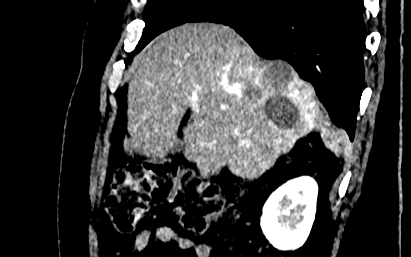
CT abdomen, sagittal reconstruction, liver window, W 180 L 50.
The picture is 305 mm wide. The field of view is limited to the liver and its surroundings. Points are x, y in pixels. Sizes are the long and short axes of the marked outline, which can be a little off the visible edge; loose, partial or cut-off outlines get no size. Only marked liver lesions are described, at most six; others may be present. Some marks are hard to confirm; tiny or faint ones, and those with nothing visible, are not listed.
{"findings": "This plane shows three marked areas, which belong to two liver lesions. (1a) Hypoattenuating part, 5.2 x 2.4 cm overall, in the right liver lobe, abutting the liver capsule, at (280, 109). (2) Slightly hypoattenuating lesion in the right lobe, at (212, 98). (1b) Round hypoattenuating part, 1.3 x 1.1 cm, in the right lobe, at (252, 93).", "appearance": "Part 1a's attenuation is about 30 HU; the adjacent liver is about 80 HU. It could be a cluster of lesions or two adjacent lesions that have merged.", "impression": "Multiple liver lesions in the right lobe, up to 5.2 cm here. All are hypoattenuating to the liver."}